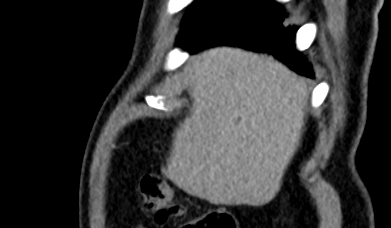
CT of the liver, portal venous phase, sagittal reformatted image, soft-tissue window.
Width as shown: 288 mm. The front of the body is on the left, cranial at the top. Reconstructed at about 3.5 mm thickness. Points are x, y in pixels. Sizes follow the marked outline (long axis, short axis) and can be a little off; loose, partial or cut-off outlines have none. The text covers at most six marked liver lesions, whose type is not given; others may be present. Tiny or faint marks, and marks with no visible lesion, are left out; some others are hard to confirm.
Description: A hypoattenuating focal lesion is seen in the right liver lobe; it measures about 0.7 x 0.5 cm on this plane. Position: (237, 120).
IMPRESSION: Hypoattenuating focal lesion in the right liver lobe, up to 7 mm here.